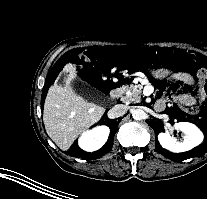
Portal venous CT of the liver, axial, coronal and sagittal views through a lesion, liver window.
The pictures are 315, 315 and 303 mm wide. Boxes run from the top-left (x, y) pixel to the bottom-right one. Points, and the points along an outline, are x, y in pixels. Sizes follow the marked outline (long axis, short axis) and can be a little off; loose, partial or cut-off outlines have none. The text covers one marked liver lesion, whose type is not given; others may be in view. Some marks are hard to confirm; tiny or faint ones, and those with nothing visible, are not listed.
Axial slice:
A hypoattenuating lesion is seen in the right liver lobe; it measures about 24 by 17 mm on this slice. It measures about 65 HU against about 115 HU in the liver around it. It lies within (57, 72) to (68, 86).
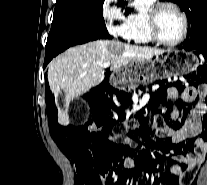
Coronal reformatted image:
30 by 17 mm. Its bounding box is (57, 89) to (67, 108).
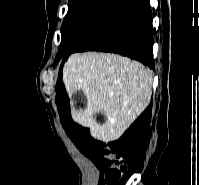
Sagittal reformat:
31 by 23 mm. Its bounding box is (72, 89) to (86, 108).
Summary: The lesion spans 18 mm transverse, 23 mm anteroposterior and 30 mm craniocaudal, volume about 7.1 mL.